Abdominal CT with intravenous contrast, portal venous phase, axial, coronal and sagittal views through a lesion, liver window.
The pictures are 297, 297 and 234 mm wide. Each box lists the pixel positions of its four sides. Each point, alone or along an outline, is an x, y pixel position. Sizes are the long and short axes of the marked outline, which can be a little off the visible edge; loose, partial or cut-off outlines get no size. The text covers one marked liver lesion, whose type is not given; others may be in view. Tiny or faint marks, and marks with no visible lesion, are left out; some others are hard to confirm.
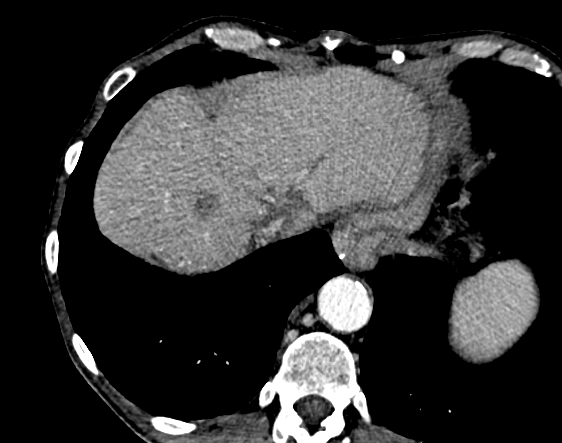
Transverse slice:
A rounded hypoattenuating lesion is seen in the liver; it measures about 17 x 15 mm on this slice. It is hypoattenuating to the liver parenchyma by about 30 HU (60 versus 90 HU). Position: left=191, top=189, right=220, bottom=220.
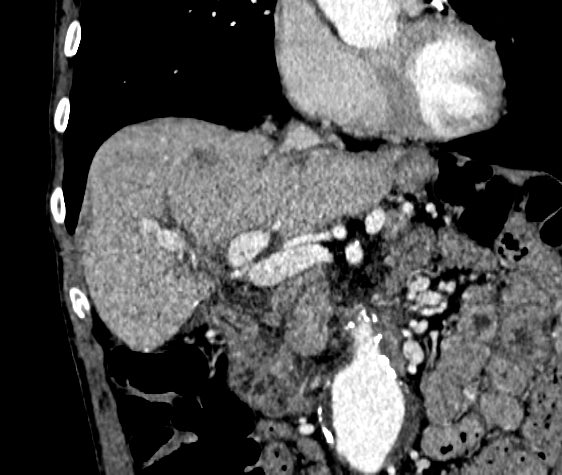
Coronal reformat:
16 x 13 mm. It lies within left=191, top=144, right=219, bottom=169.
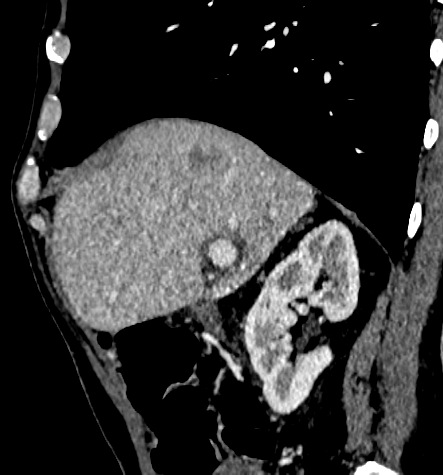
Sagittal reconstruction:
17 x 14 mm. It lies within left=189, top=144, right=220, bottom=169.
Impression: The lesion spans 16 mm transverse, 17 mm anteroposterior and 14 mm craniocaudal, volume about 1.9 mL.